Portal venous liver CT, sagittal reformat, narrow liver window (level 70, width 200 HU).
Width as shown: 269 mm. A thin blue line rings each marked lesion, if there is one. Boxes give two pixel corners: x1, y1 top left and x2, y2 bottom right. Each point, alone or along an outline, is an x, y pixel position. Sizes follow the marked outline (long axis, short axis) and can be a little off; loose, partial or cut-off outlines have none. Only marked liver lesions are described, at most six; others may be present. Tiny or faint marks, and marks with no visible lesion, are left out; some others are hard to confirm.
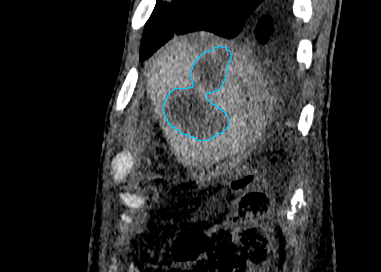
This plane shows a poorly enhancing, hypoattenuating lesion in the right lobe, about 67 by 46 mm overall. It measures about 40 HU against about 75 HU in the liver around it. It may consist of adjoining lesions.